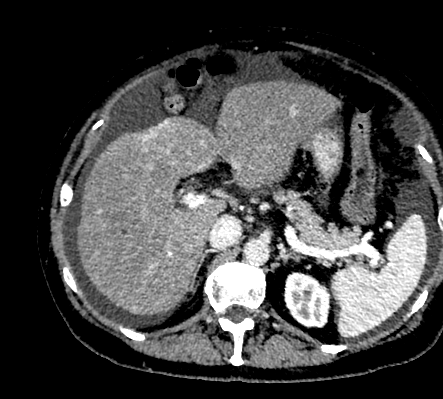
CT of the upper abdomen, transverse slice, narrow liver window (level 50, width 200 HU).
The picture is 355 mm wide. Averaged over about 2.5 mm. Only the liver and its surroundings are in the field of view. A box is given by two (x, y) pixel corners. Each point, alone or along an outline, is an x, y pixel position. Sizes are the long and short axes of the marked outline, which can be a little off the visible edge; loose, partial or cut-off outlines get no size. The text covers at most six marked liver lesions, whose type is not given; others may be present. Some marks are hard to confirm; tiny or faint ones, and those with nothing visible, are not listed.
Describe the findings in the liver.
A hyperattenuating focal lesion is seen in the left lobe. It is larger on the slices below.
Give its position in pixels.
Position: (293, 111).